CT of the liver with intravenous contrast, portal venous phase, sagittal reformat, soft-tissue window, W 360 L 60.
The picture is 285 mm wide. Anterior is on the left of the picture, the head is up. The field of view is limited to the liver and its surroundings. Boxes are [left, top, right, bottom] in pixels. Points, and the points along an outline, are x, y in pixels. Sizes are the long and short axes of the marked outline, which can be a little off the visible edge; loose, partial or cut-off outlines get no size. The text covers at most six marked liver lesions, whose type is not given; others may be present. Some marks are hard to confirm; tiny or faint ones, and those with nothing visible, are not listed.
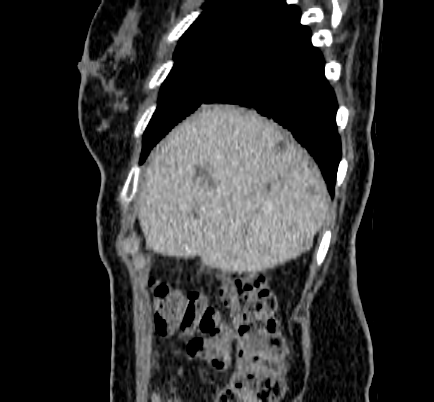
Description: This plane shows three marked liver lesions. (1) 20 by 14 mm oval hypoattenuating, poorly enhancing lesion in the right lobe, outline 195,165 209,165 211,168 213,176 216,180 215,188 213,188 212,191 205,191 204,188 201,188 201,186 195,182. (2) Hypoattenuating lesion in the right liver lobe, at (269, 187). This plane passes near its edge. (3) Hypoattenuating lesion, 6 mm, in the right liver lobe, posteriorly, outline 277,143 285,143 285,148 278,148. Lesion 3 is too small to characterize. Lesion 1's attenuation is about 55 HU; the adjacent liver is about 110 HU.
Impression: Multiple liver lesions in the right lobe, up to 2.0 cm here. All are hypoattenuating to the liver.